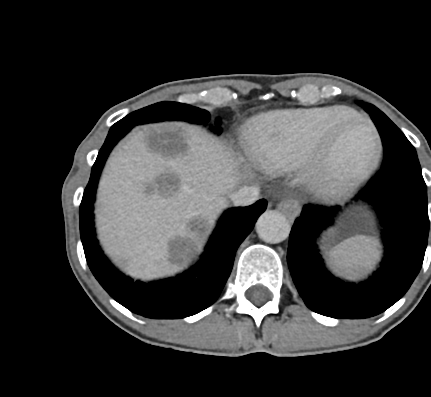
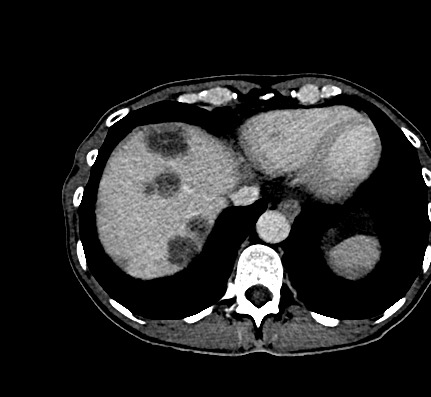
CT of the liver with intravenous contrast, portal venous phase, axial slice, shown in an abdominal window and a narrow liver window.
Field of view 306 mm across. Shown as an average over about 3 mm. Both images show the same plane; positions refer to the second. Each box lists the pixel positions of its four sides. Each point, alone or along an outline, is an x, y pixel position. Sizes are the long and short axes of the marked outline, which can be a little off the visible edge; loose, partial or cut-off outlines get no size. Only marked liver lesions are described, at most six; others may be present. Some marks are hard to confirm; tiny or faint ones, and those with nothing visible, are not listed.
On this image: There are at least three marked areas on this slice; they are parts of at least two liver lesions. (1a) 35 x 26 mm oval hypoattenuating, poorly enhancing part in the liver, abutting the liver capsule, within left=144, top=125, right=189, bottom=158. (2) Hypoattenuating, poorly enhancing lesion, 40 x 22 mm, mostly in the right hepatic lobe, within left=168, top=217, right=210, bottom=265. (1b) 28 x 19 mm poorly enhancing, hypoattenuating part mostly in the right hepatic lobe, within left=144, top=170, right=180, bottom=197. Part 1a's attenuation is about 40 HU; the adjacent liver is about 95 HU.
Impression: Multiple liver lesions, up to 4.0 cm here. All are hypoattenuating to the liver.